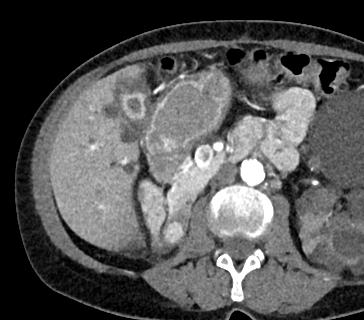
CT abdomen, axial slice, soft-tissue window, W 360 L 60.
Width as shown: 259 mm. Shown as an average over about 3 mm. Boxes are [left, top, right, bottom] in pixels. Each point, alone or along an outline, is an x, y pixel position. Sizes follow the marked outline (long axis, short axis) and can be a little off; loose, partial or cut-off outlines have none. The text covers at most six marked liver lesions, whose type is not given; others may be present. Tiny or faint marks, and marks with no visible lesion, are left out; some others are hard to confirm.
Five focal liver lesions are marked on this slice. (1) Round hypoattenuating focal lesion, 14 x 13 mm, in the right liver lobe, outline 124,125 130,125 138,130 139,137 137,140 134,142 124,142 121,139 121,132. (2) 14 x 10 mm ovoid hypoattenuating lesion in the right lobe, anteriorly, outline 110,104 115,104 120,108 121,113 119,116 114,118 107,117 103,113 103,108. (3) Hypoattenuating focal lesion, 8 mm, in the right liver lobe, outline 127,164 132,164 134,166 134,169 131,173 128,173 124,170 124,166. (4) 5 mm hypoattenuating lesion in the right liver lobe, outline 112,160 116,160 117,164 115,166 111,165. (5) 5 mm hypoattenuating focal lesion in the right hepatic lobe, outline 90,138 94,138 95,142 93,144 89,143. At this size, lesions 3, 4 and 5 are too small to characterize. Lesion 1 measures about 20 HU against about 100 HU in the liver around it.